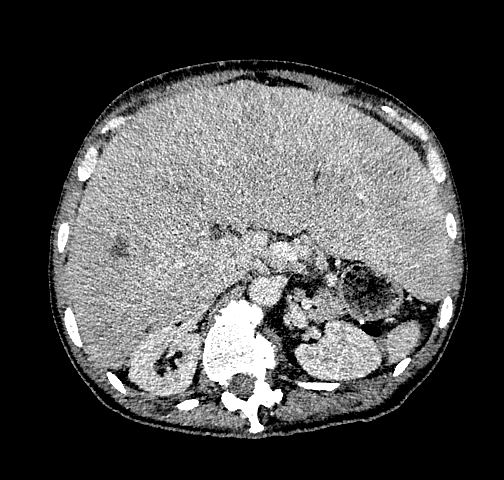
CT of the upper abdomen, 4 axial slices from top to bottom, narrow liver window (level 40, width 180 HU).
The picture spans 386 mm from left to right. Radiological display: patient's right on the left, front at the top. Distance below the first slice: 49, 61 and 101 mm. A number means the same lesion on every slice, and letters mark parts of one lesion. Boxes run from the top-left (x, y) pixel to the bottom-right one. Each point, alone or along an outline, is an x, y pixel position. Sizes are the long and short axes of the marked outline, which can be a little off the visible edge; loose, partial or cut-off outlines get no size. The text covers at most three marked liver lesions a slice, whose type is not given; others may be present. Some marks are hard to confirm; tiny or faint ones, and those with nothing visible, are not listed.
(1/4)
This slice shows at least two marked liver lesions. (1) Slightly hypoattenuating mass, in the left hepatic lobe, at (254, 114). (2) Round hypoattenuating focal lesion, 2.0 x 1.7 cm, in the right hepatic lobe, within (108, 235) to (129, 260). Lesion 1 measures about 65 HU against about 75 HU in the liver around it. It could be a cluster of lesions or two adjacent lesions that have merged.
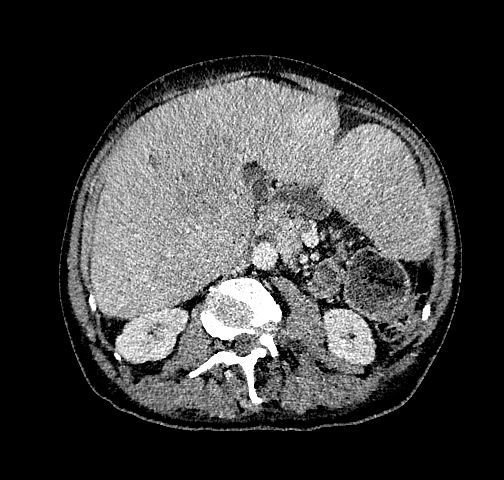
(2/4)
(3) There is a hypoattenuating lesion in the liver. Location on the image: (155, 165).
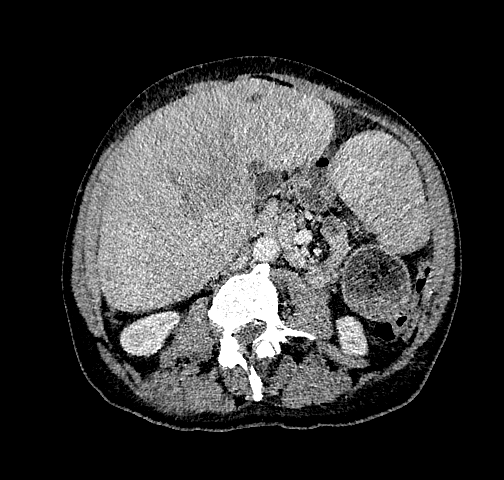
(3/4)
Two marked liver lesions are seen on this slice. (3) Faintly hypoattenuating mass lesion, mostly in the left hepatic lobe, at (217, 181). (4) 0.8 cm hypoattenuating lesion in the left lobe, within (251, 93) to (260, 102). Lesion 4 is too small to characterize. Lesion 3 measures about 55 HU against about 65 HU in the liver around it.
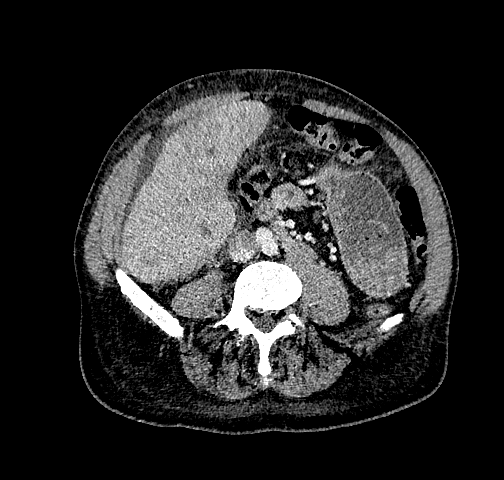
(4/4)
Two focal liver lesions are marked on this slice. (5) 1.0 x 0.7 cm ovoid hypoattenuating lesion in the liver, within (200, 224) to (210, 235). (6) 0.8 cm hypoattenuating lesion in the liver, within (206, 148) to (215, 156). Lesion 6 is too small to characterize. Lesion 5's attenuation is about 30 HU; the adjacent liver is about 70 HU.
IMPRESSION: Six marked liver lesions are seen on these slices in both lobes.